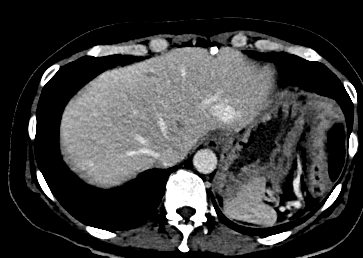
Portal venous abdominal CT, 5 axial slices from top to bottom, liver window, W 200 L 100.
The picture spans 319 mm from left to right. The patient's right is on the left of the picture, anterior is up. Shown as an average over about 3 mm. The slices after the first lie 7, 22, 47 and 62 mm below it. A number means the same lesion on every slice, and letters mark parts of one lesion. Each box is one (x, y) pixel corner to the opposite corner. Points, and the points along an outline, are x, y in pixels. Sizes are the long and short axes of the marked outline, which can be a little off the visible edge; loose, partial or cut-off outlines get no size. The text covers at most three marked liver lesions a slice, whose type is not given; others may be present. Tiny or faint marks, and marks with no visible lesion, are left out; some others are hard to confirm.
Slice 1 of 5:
(1) This slice shows a hyperattenuating lesion in the left liver lobe, about 2.0 x 1.6 cm. It measures about 155 HU against about 115 HU in the liver around it. Location on the image: (215, 105) to (235, 122).
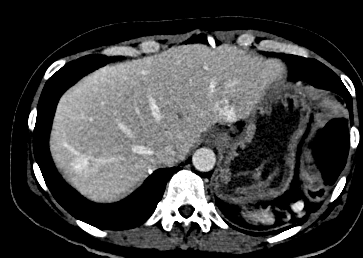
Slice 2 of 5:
Two marked liver lesions are seen on this slice. (2) Hyperattenuating lesion, 1.8 x 1.6 cm, in the right lobe, within (72, 159) to (90, 175). (1) Hyperattenuating lesion in the left lobe, at (228, 115). Lesion 2 measures about 155 HU against about 125 HU in the liver around it.
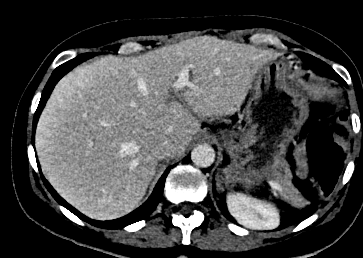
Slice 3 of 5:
No liver lesion is outlined on this slice.
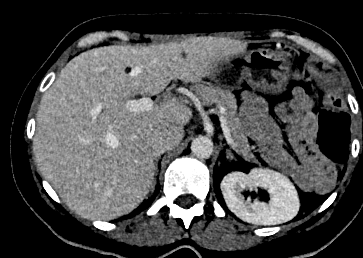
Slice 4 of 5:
(3) This slice shows a hypoattenuating lesion in the liver, about 0.6 cm. It is too small to characterize. Its bounding box is (125, 67) to (130, 73).
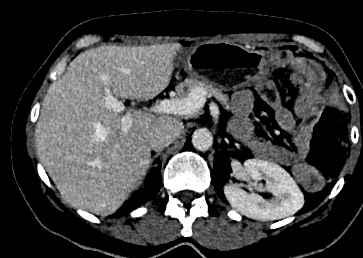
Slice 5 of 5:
No liver lesion is outlined on this slice.
Impression: Three liver lesions are marked in the scan in both lobes.